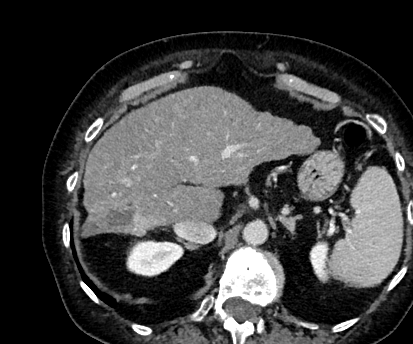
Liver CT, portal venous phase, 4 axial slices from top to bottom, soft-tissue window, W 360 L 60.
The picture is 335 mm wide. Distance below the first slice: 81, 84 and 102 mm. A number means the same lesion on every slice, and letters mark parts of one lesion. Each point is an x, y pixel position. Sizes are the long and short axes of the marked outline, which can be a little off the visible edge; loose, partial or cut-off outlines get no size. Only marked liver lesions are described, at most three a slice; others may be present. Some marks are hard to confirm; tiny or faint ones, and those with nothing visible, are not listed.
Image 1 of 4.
(1) This slice shows a poorly enhancing, hypoattenuating lesion in the right lobe, about 21 by 10 mm. Its attenuation is about 40 HU; the adjacent liver is about 80 HU.
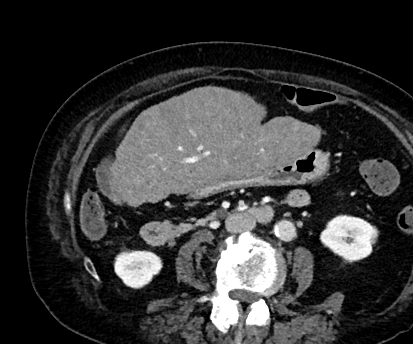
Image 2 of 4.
(2) This slice shows a faintly hypoattenuating lesion in the liver, about 12 by 11 mm. It measures about 60 HU against about 75 HU in the liver around it. Position: (165, 110).
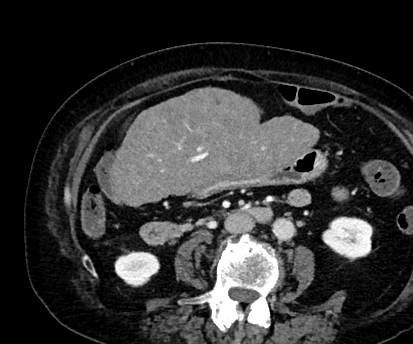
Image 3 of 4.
At least two marked liver lesions are seen on this slice. (2) Slightly hypoattenuating lesion, in the liver, at (165, 109). (3) Hypoattenuating lesion, 4 mm, in the left lobe, at (217, 101). Lesion 3 is too small to characterize. Lesion 2 is hypoattenuating to the liver parenchyma by about 15 HU (60 versus 75 HU).
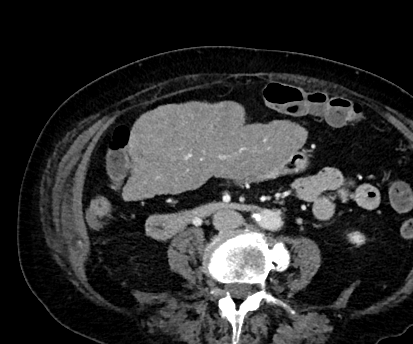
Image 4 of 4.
No focal liver lesion is marked on this slice. Liver attenuation is about 75 HU.
Impression: Three marked liver lesions are seen on these slices in both lobes.